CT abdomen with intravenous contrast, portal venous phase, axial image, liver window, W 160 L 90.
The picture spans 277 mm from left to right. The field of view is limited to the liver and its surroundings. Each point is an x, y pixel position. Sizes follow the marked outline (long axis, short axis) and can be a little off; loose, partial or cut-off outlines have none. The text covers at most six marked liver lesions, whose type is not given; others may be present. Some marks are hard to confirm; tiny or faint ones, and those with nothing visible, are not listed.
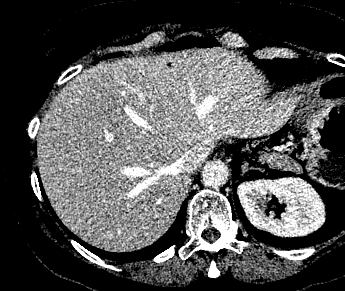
On this image: Hypoattenuating lesion in the left lobe, about 0.4 cm. At this size it is too small to characterize. Location on the image: (168, 64).
IMPRESSION: Hypoattenuating lesion, 4 mm, in the left lobe.